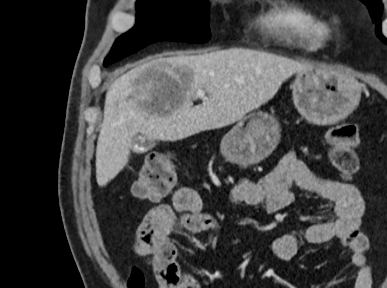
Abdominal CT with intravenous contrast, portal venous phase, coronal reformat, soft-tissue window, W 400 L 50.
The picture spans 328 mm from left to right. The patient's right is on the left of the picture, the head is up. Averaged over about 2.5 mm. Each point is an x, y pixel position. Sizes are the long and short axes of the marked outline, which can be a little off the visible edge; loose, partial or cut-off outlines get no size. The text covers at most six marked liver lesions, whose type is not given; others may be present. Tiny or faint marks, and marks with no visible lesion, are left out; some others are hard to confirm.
This plane shows a hypoattenuating mass lesion in the liver, about 58 by 46 mm. It measures about 50 HU against about 110 HU in the liver around it. It enhances only in part, measuring from about 25 to 85 HU.